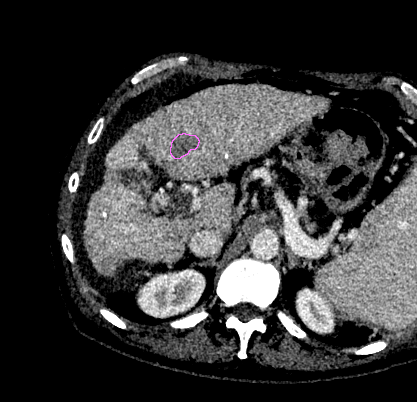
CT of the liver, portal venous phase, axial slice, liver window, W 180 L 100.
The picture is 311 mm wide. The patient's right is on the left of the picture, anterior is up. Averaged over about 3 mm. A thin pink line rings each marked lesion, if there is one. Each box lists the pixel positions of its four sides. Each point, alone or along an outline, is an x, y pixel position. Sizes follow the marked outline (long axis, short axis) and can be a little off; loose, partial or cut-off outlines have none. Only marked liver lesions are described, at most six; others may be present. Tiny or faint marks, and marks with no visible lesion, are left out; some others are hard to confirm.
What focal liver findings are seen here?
This slice shows an oval hypoattenuating lesion in the liver, about 2.2 x 1.4 cm.
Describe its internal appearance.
Its attenuation is about 80 HU; the adjacent liver is about 110 HU.